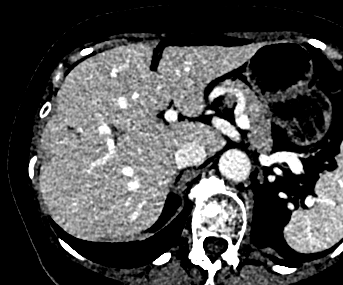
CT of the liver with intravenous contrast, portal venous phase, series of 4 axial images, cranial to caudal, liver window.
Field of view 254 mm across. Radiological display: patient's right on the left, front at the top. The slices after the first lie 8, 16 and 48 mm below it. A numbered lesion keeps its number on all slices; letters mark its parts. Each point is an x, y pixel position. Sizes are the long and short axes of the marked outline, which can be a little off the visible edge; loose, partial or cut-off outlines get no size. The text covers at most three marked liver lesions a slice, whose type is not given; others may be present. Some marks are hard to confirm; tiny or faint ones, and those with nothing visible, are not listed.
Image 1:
(1) A hypoattenuating lesion is seen in the right lobe; it measures about 12 by 6 mm on this slice. It measures about 90 HU against about 125 HU in the liver around it. It lies at (71, 130).
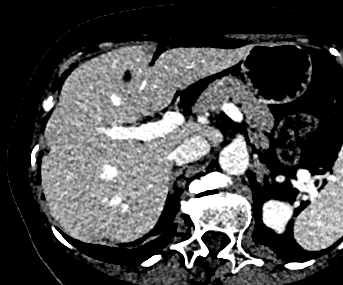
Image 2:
(2) There is a hypoattenuating lesion in the liver, measuring about 8 mm. It lies at (127, 76).
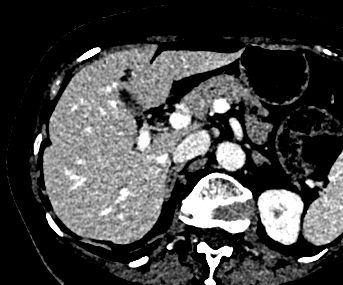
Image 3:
(2) Ovoid hypoattenuating lesion in the liver, about 10 by 6 mm. Location on the image: (127, 75).
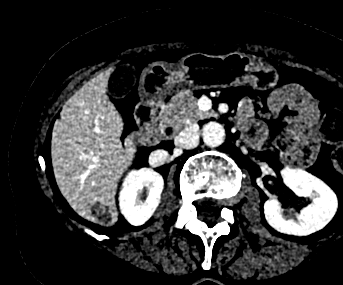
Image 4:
(3) Hypoattenuating lesion in the right lobe, toward the back, about 18 by 14 mm. It measures about 70 HU against about 125 HU in the liver around it.
Impression: Three marked liver lesions are seen on these slices. The largest is 1.6 x 1.6 x 1.3 cm in extent (transverse x anteroposterior x craniocaudal), about 1.6 mL.